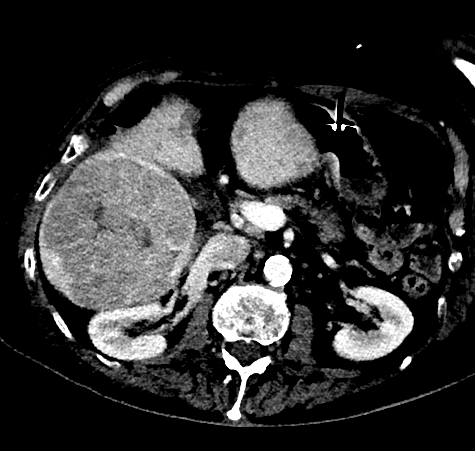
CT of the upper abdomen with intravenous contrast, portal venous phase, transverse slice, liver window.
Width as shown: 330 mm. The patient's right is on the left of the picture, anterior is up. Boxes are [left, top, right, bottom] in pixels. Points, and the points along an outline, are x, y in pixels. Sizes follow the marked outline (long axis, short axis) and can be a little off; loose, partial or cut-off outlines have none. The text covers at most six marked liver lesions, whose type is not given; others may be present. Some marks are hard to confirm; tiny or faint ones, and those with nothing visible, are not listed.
Description: This slice shows two marked liver lesions. (1) 106 by 100 mm rounded hypoattenuating lesion mostly in the right hepatic lobe, within [43, 159, 190, 308]. (2) Hypoattenuating lesion, in the left lobe, at (186, 123). It is larger on the slices above. Lesion 1's attenuation is about 85 HU; the adjacent liver is about 105 HU.
Summary: Multiple liver lesions in both lobes, up to 10.6 cm here.